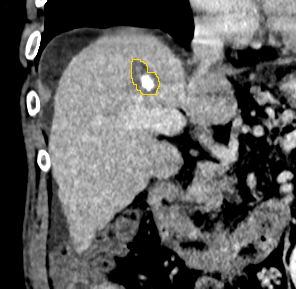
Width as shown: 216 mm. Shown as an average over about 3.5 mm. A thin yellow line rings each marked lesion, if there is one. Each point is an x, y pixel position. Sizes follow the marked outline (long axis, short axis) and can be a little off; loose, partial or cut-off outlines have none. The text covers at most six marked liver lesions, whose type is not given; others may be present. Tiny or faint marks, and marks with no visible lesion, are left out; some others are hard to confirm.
Abdominal CT, coronal reconstruction, liver window.
- Findings: There is a heterogeneous lesion in the liver, measuring about 29 x 16 mm.
- Appearance: A markedly hyperattenuating focus of over 300 HU lies within it.
- Impression: Heterogeneous lesion, 2.9 cm, in the liver.